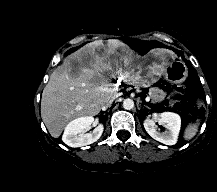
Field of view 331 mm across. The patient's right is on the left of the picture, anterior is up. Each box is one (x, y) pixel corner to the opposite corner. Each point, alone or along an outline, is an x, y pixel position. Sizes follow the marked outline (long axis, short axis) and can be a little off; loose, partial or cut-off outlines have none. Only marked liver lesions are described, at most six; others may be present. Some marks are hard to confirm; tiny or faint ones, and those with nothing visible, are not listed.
CT of the liver, portal venous phase, transverse slice, liver window.
Large hypoattenuating mass lesion in the liver. Its attenuation is about 80 HU; the adjacent liver is about 105 HU. It could be a cluster of lesions or two adjacent lesions that have merged. It lies at (121, 58).